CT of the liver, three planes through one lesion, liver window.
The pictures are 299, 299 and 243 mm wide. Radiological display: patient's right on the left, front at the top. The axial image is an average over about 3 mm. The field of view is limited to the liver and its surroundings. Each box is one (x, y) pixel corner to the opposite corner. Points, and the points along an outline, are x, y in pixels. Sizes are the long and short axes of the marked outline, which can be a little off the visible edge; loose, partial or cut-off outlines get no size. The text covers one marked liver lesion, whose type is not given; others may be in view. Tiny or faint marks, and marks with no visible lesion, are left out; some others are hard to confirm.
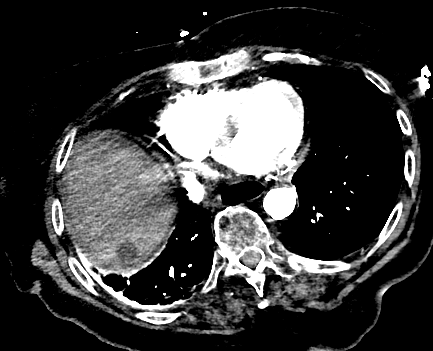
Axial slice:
There is a hypoattenuating lesion in the right hepatic lobe, posteriorly. It measures about 15 HU against about 55 HU in the liver around it. Position: (127, 253).
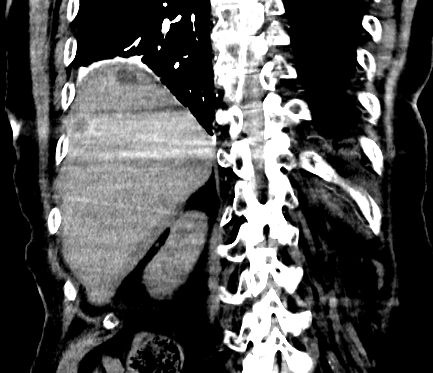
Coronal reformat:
16 x 13 mm. Its bounding box is (117, 67) to (137, 84).
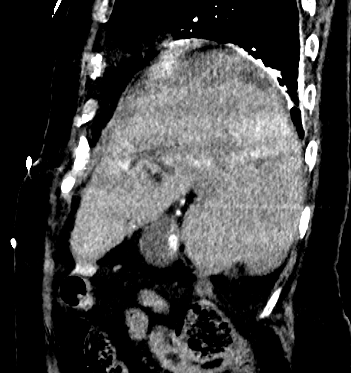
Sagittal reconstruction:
21 x 13 mm. Position: (241, 67) to (269, 89).
Conclusion: Hypoattenuating lesion in the right hepatic lobe.